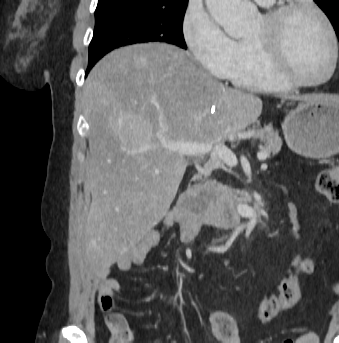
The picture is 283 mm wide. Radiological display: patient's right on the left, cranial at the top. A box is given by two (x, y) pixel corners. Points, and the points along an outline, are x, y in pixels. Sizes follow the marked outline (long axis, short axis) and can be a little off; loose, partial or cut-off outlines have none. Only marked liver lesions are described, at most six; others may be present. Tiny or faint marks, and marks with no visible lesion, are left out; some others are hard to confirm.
CT abdomen, coronal reconstruction, soft-tissue window, W 400 L 40.
This plane shows at least three marked liver lesions. (1) 35 x 29 mm hyperattenuating lesion mostly in the right hepatic lobe, within (114, 113)-(151, 150). (2) Hyperattenuating lesion, 10 x 10 mm, in the left lobe, within (192, 113)-(203, 123). (3) 9 mm hyperattenuating lesion in the liver, within (136, 57)-(145, 67). Lesion 3 is too small to characterize. Lesion 1's attenuation is about 95 HU; the adjacent liver is about 70 HU.